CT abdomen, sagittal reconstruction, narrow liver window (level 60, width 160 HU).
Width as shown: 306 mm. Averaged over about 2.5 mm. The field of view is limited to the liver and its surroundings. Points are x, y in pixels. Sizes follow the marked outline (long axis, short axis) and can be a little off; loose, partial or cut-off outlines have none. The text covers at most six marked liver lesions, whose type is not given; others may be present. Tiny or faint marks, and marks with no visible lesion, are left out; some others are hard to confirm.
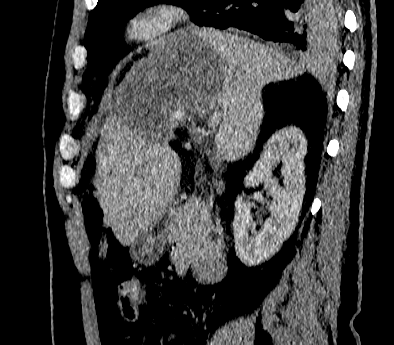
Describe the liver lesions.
There is a hypoattenuating lesion in the liver, measuring about 9.5 x 6.2 cm.
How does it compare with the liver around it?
It measures about 45 HU against about 65 HU in the liver around it.